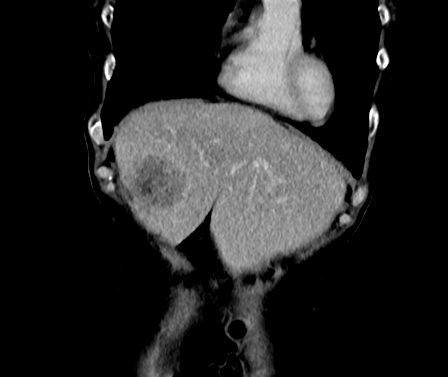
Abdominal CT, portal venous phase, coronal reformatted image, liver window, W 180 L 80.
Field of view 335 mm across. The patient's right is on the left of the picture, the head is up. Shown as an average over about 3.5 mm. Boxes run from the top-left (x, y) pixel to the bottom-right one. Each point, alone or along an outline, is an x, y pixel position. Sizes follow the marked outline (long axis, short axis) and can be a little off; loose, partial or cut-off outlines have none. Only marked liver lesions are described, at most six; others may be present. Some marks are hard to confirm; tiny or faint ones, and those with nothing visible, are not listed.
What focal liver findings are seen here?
This plane shows a rounded hypoattenuating lesion in the liver, about 4.3 x 4.0 cm.
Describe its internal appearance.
It is hypoattenuating to the liver parenchyma by about 25 HU (65 versus 90 HU).
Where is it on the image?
It lies within (131, 156) to (183, 212).